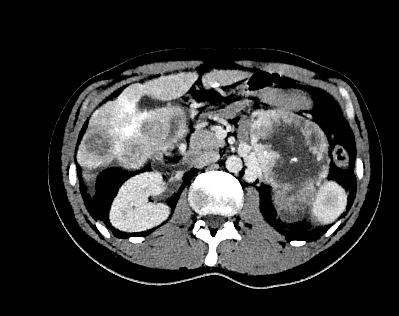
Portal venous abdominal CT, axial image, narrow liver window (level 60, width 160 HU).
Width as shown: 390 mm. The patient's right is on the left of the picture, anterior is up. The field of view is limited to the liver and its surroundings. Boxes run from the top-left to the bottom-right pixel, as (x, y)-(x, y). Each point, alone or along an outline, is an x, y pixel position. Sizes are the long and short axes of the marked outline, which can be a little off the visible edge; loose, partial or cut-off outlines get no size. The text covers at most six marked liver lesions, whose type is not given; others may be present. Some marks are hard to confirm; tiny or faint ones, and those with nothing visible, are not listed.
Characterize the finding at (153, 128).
Almost isoattenuating lesion in the liver. It is larger on the slices below. Its attenuation is about 80 HU; the adjacent liver is about 75 HU. Its outline is notched, as when neighboring lesions touch.
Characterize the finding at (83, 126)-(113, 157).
Round poorly enhancing, hypoattenuating lesion in the right lobe, about 32 by 31 mm. Its attenuation is about 60 HU; the adjacent liver is about 95 HU.
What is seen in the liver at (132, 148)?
Slightly hypoattenuating focal lesion in the right lobe. It is larger on the slices below. It is hypoattenuating to the liver parenchyma by about 15 HU (80 versus 95 HU).